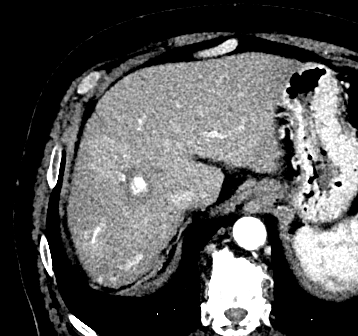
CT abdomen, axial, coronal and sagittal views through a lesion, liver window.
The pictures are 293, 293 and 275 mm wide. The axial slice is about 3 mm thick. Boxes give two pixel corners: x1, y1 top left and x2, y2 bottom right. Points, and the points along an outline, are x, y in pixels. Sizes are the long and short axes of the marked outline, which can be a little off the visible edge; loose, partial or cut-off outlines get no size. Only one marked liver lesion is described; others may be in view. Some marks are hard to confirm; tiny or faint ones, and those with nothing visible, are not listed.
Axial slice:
There is a heterogeneous lesion in the right liver lobe. Position: (139, 189).
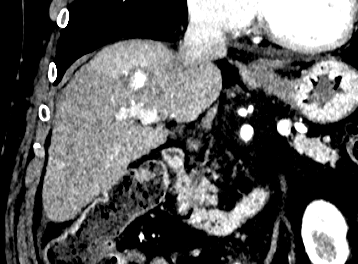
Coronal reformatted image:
26 by 22 mm. Its bounding box is x1=122 y1=66 x2=153 y2=92.
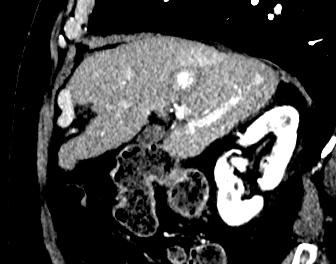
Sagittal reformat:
Location on the image: (185, 80).
Impression: Heterogeneous lesion in the right liver lobe.